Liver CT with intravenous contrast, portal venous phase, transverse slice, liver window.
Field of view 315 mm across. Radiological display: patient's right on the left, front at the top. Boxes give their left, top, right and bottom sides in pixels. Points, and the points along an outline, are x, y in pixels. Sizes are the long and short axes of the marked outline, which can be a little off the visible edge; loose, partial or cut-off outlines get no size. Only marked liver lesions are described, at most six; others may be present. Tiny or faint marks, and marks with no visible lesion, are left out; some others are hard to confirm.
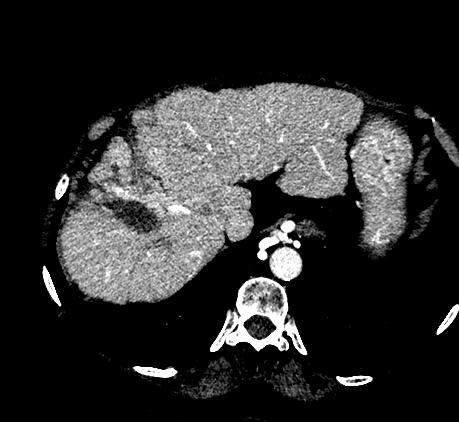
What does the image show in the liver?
A hypoattenuating, poorly enhancing mass lesion is seen in the right liver lobe; it measures about 44 x 18 mm on this slice.
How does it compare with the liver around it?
Its attenuation is about 45 HU; the adjacent liver is about 115 HU.
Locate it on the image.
Its edge follows (106, 196) (112, 196) (124, 201) (135, 201) (144, 205) (156, 216) (158, 221) (157, 226) (148, 232) (137, 231) (127, 225) (122, 219) (115, 216) (111, 211) (100, 206) (100, 199).